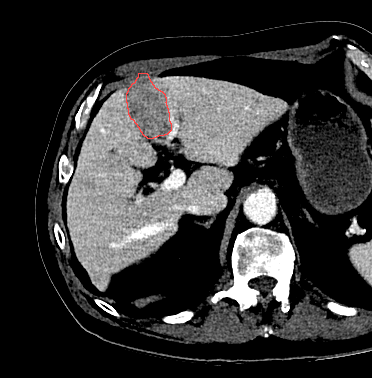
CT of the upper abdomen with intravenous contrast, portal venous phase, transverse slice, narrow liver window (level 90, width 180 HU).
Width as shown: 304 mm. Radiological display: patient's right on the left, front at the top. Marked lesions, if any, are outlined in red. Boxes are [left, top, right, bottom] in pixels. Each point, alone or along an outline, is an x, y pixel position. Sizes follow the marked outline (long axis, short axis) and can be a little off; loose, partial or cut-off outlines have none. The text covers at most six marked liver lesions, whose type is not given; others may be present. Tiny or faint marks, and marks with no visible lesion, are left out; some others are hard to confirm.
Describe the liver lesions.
This slice shows a hypoattenuating mass mostly in the right hepatic lobe, about 53 by 32 mm.
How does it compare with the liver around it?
Its attenuation is about 85 HU; the adjacent liver is about 115 HU.